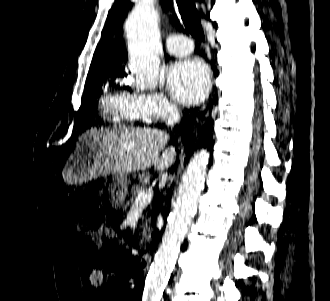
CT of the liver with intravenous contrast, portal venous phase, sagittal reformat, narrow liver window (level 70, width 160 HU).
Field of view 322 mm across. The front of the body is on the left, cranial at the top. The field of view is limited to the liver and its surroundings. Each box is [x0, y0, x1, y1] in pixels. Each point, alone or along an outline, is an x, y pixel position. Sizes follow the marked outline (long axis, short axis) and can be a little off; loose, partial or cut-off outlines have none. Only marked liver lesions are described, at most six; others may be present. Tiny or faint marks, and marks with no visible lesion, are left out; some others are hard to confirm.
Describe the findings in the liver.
There is an ovoid poorly enhancing, hypoattenuating mass lesion in the left hepatic lobe, measuring about 44 by 28 mm.
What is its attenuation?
It measures about 35 HU against about 65 HU in the liver around it.
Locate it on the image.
Its edge follows 82,135 90,135 98,143 101,151 95,162 95,165 90,173 88,175 85,175 84,177 76,177 75,175 70,175 69,173 67,173 65,171 65,162 70,153 71,147 76,142 77,139 79,137 81,137.